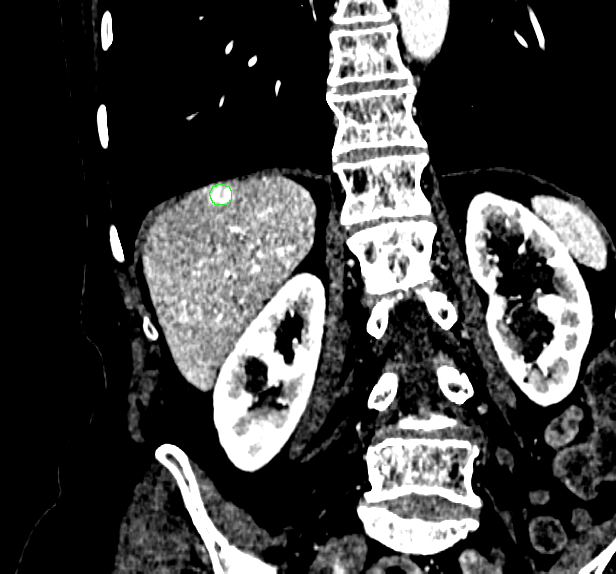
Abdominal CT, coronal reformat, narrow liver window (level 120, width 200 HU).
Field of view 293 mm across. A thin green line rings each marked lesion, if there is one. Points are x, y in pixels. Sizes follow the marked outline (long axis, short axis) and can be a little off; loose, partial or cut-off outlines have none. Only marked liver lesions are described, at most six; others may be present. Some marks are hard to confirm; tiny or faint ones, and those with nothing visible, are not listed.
FINDINGS: There is a round hyperattenuating focal lesion in the right hepatic lobe, subcapsular, measuring about 10 x 9 mm.
Conclusion: Round hyperattenuating focal lesion in the right hepatic lobe, up to 1.0 cm here.